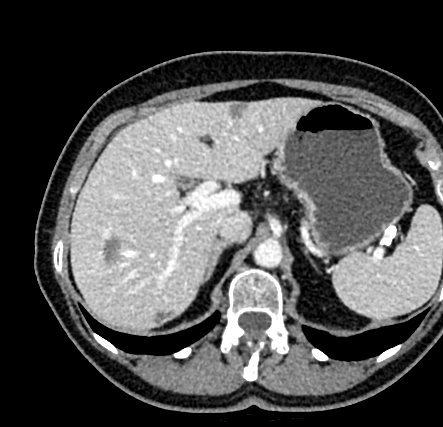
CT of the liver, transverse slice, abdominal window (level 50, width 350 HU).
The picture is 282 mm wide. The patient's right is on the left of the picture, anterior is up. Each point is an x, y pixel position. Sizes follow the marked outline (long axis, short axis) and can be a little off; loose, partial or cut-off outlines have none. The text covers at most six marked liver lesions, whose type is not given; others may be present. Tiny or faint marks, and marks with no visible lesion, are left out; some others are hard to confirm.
This slice shows three marked liver lesions. (1) Ovoid hypoattenuating focal lesion, 18 by 11 mm, in the right lobe, at (111, 251). (2) Hypoattenuating lesion in the right liver lobe, toward the back, at (162, 317). (3) 11 by 10 mm rounded hypoattenuating lesion in the left hepatic lobe, subcapsular, at (236, 110). Lesion 1 is hypoattenuating to the liver parenchyma by about 80 HU (60 versus 140 HU). Its margin is well defined.